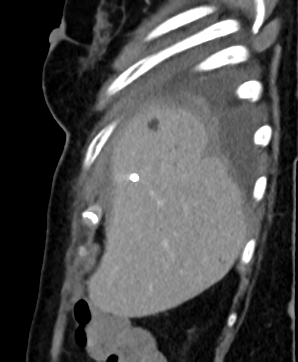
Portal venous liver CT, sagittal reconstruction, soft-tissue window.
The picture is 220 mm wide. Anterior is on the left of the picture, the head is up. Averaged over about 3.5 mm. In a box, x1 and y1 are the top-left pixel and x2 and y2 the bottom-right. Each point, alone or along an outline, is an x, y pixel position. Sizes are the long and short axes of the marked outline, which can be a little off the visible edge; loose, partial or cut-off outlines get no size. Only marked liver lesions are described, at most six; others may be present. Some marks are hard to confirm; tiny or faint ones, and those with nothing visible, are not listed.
On this image: Round hypoattenuating lesion in the right liver lobe, about 10 by 9 mm. Its attenuation is about 0 HU; the adjacent liver is about 80 HU. Its margin is well defined. Outline: 153,118 156,118 158,121 156,130 148,128 148,122.
Summary: Round hypoattenuating lesion, 1.0 cm, in the right liver lobe.